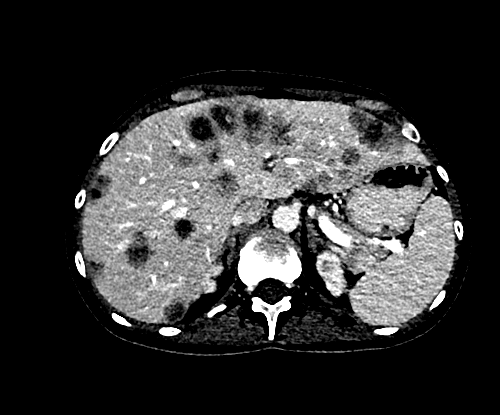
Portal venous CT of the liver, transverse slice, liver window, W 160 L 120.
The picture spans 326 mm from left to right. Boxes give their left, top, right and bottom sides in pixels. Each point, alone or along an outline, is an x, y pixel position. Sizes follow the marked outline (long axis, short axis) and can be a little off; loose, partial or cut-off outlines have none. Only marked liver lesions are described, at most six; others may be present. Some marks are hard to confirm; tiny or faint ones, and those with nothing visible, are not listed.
FINDINGS: There are 12 marked areas on this slice; they are parts of nine liver lesions. (1a) Large hypoattenuating part, mostly in the left hepatic lobe, at (254, 122). (2) 40 x 22 mm hypoattenuating mass in the left liver lobe, outline (355, 110) (365, 110) (370, 114) (377, 116) (383, 122) (389, 123) (398, 134) (398, 145) (400, 147) (399, 151) (393, 152) (376, 150) (363, 146) (359, 142) (357, 134) (350, 122) (350, 114). (3) Hypoattenuating lesion, 22 x 17 mm, in the right lobe, outline (138, 233) (145, 238) (151, 250) (151, 255) (143, 265) (134, 266) (128, 261) (126, 251). (4) Oval hypoattenuating focal lesion, 18 x 12 mm, in the right hepatic lobe, outline (99, 175) (107, 177) (110, 182) (99, 197) (92, 198) (88, 195) (87, 190) (93, 183) (93, 177). (1b) Rounded hypoattenuating part, 14 x 12 mm, in the left liver lobe, outline (351, 146) (358, 149) (359, 159) (355, 164) (346, 166) (341, 161) (341, 155) (345, 148). (5) Round hypoattenuating, poorly enhancing focal lesion, 14 x 12 mm, in the right hepatic lobe, posteriorly, subcapsular, outline (177, 303) (184, 307) (184, 314) (179, 320) (171, 321) (166, 316) (166, 309). Part 1a is hypoattenuating to the liver parenchyma by about 50 HU (90 versus 140 HU). It enhances only in part. It could be a cluster of lesions or two adjacent lesions that have merged.
Summary: Multiple liver lesions in both lobes. All are hypoattenuating to the liver.